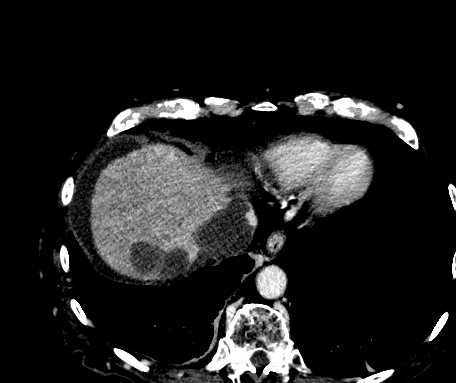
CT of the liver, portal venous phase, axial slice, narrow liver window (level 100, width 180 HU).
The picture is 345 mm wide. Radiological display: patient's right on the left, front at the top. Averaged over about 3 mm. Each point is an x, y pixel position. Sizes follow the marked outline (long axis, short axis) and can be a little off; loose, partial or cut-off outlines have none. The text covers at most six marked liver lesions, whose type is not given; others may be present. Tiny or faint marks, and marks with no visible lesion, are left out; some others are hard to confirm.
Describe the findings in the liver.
This slice shows two marked areas that join into one lesion outside it. (1a) Oval poorly enhancing, hypoattenuating part, 5.3 x 3.7 cm, in the liver, abutting the liver capsule, at (228, 232). (1b) 4.6 x 2.5 cm poorly enhancing, hypoattenuating part in the right hepatic lobe, posteriorly, at (146, 259).
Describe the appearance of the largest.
Part 1a is hypoattenuating to the liver parenchyma by about 65 HU (45 versus 110 HU).